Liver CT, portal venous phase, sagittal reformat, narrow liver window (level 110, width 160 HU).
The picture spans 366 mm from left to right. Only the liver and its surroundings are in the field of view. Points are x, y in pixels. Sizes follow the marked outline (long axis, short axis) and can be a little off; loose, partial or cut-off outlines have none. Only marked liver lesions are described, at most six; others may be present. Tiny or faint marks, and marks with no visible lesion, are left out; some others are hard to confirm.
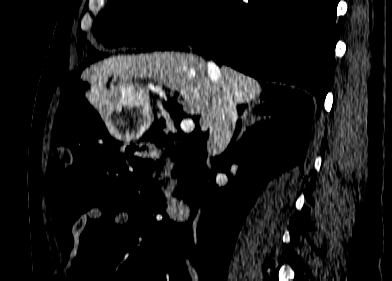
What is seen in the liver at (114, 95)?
Hypoattenuating lesion in the left liver lobe. It measures about 105 HU against about 125 HU in the liver around it.
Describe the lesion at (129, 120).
Round hypoattenuating lesion mainly in the left lobe, about 35 x 32 mm. It measures about 65 HU against about 120 HU in the liver around it.